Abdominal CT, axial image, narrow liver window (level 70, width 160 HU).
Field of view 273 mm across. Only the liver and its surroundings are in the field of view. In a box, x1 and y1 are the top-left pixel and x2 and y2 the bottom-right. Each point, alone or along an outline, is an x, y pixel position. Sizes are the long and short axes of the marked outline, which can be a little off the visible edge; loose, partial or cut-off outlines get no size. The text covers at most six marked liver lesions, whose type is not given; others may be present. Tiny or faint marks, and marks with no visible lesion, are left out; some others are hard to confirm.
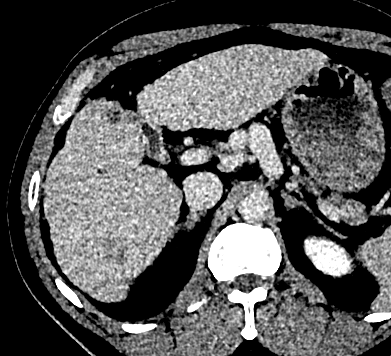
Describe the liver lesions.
There is a round hypoattenuating focal lesion in the right lobe, anteriorly, measuring about 1.2 x 1.1 cm.
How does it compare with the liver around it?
It measures about 45 HU against about 90 HU in the liver around it.
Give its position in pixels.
Location on the image: x1=106 y1=107 x2=120 y2=122.